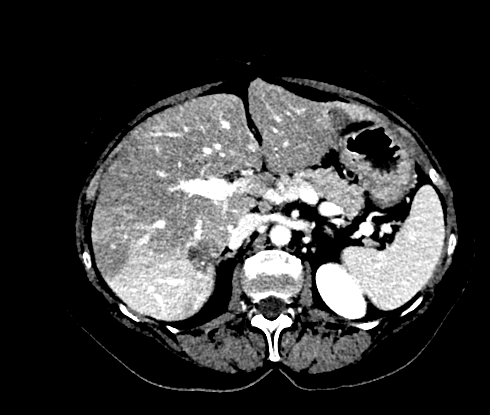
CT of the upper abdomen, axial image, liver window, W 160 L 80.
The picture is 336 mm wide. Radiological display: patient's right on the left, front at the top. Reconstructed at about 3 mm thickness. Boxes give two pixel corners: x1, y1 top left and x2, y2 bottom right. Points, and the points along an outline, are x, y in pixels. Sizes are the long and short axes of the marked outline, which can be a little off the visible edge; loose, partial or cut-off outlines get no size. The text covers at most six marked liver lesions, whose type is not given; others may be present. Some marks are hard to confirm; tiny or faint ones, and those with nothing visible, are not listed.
On this image: This slice shows at least three marked liver lesions. (1) Hypoattenuating lesion mainly in the right lobe, at (203, 255). This slice passes near its lower end. (2) Faintly hypoattenuating focal lesion in the right hepatic lobe, toward the back, at (112, 261). (3) Hypoattenuating focal lesion in the left hepatic lobe, at (337, 115). Lesion 1 measures about 75 HU against about 115 HU in the liver around it. Its attenuation is heterogeneous, from about 45 to 110 HU.
IMPRESSION: Multiple liver lesions in both lobes. All are hypoattenuating to the liver.